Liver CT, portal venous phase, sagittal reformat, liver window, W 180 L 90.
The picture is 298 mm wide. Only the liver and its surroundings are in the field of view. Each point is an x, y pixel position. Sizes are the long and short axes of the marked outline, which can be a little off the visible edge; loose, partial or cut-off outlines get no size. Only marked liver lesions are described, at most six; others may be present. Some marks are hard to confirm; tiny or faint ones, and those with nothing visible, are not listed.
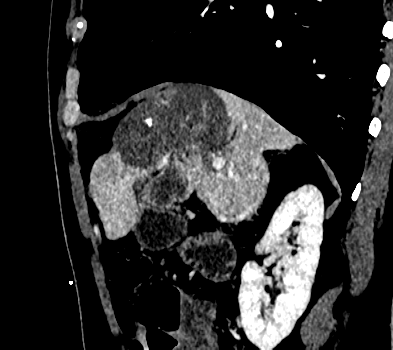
{"findings": "This plane shows two marked areas that join into one lesion outside it. (1a) Poorly enhancing, hypoattenuating part, 8.9 x 5.6 cm, in the liver, subcapsular, at (190, 119). (1b) 3.6 x 2.7 cm ovoid hypoattenuating part mostly in the right hepatic lobe, at (170, 185).", "appearance": "Part 1a is hypoattenuating to the liver parenchyma by about 50 HU (50 versus 100 HU)."}